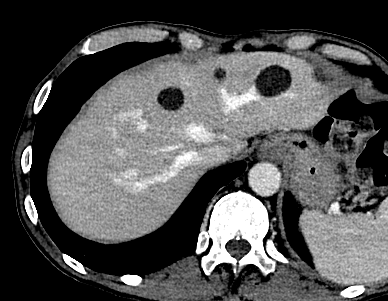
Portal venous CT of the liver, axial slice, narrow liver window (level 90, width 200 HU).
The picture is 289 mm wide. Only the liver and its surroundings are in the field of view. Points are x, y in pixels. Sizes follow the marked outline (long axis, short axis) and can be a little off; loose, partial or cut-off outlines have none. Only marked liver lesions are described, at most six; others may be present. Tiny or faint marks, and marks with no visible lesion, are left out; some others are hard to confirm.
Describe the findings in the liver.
Four marked liver lesions are seen on this slice. (1) 26 by 21 mm hypoattenuating focal lesion in the left liver lobe, at (272, 81). (2) 18 by 17 mm rounded hypoattenuating lesion in the liver, at (171, 98). (3) Rounded hypoattenuating focal lesion, 10 by 9 mm, in the left hepatic lobe, at (220, 74). (4) Hypoattenuating lesion, in the left lobe, at (320, 75). This slice passes near its upper end.
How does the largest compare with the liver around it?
Lesion 1 measures about 10 HU against about 115 HU in the liver around it. Its margin is well defined.